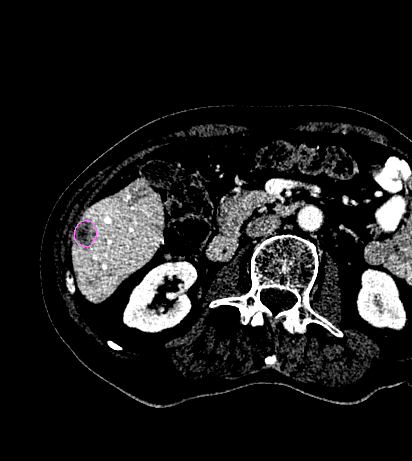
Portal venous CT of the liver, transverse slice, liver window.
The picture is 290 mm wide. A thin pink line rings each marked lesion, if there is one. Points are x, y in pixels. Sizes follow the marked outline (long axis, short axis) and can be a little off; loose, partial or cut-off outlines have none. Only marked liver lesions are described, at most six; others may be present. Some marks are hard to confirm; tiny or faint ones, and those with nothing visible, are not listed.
There is a rounded hypoattenuating lesion in the right hepatic lobe, measuring about 18 by 15 mm. It measures about 65 HU against about 130 HU in the liver around it.